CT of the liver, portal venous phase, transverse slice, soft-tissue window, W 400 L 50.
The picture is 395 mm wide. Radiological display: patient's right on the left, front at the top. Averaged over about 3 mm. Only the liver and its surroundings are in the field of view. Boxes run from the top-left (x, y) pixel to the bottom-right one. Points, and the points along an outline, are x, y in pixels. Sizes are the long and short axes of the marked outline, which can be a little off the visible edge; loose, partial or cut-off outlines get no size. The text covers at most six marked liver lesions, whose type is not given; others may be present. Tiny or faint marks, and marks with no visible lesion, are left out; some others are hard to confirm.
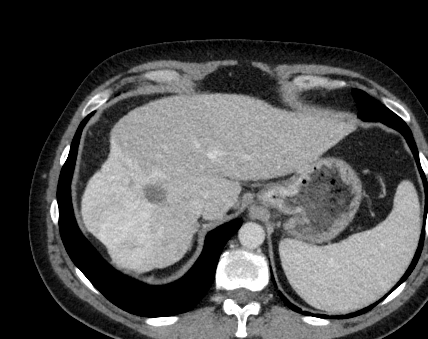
- Findings: A hypoattenuating, poorly enhancing lesion is seen in the right lobe; it measures about 2.2 x 1.8 cm on this slice.
- Appearance: It measures about 45 HU against about 125 HU in the liver around it.
- Position: It lies within (144, 184) to (166, 203).
- Impression: Hypoattenuating, poorly enhancing lesion, 2.2 cm, in the right lobe.